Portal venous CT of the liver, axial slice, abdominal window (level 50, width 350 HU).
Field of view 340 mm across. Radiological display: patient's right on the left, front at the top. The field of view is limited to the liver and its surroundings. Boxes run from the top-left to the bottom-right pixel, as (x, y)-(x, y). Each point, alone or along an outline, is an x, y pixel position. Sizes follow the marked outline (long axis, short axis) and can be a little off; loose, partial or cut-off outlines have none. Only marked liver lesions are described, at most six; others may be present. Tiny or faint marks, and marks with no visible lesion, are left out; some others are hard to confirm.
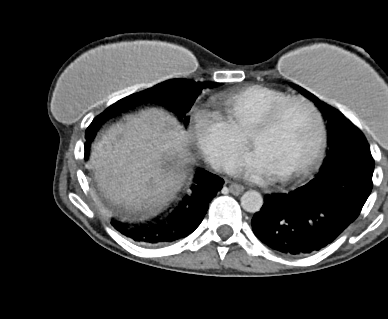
Description: This slice shows a round poorly enhancing, hypoattenuating focal lesion in the right hepatic lobe, about 1.8 x 1.5 cm. It is hypoattenuating to the liver parenchyma by about 30 HU (50 versus 80 HU). Position: (161, 153)-(179, 170).
IMPRESSION: Round poorly enhancing, hypoattenuating focal lesion, 1.8 cm, in the right hepatic lobe.